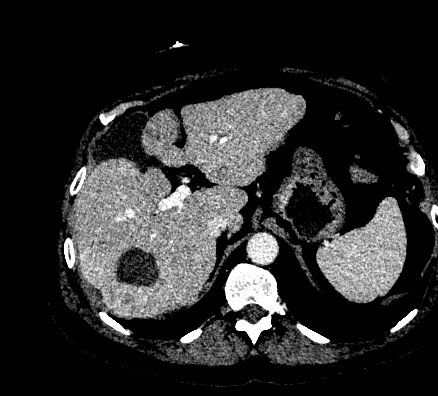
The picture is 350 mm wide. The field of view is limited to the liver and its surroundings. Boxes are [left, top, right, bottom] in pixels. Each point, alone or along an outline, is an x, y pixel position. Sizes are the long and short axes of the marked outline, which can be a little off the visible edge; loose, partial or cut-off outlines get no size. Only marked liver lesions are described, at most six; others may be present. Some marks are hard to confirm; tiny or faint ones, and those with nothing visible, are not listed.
Liver CT with intravenous contrast, portal venous phase, axial image, liver window, W 160 L 90.
- Findings: This slice shows two marked liver lesions. (1) Round hypoattenuating mass lesion, 35 by 31 mm, in the right hepatic lobe, toward the back, within [116, 248, 158, 285]. (2) Mildly hypoattenuating lesion in the liver, at (221, 172).
- Appearance: Lesion 1's attenuation is about 30 HU; the adjacent liver is about 105 HU. It is well defined.
- Impression: Multiple liver lesions, up to 3.5 cm here.